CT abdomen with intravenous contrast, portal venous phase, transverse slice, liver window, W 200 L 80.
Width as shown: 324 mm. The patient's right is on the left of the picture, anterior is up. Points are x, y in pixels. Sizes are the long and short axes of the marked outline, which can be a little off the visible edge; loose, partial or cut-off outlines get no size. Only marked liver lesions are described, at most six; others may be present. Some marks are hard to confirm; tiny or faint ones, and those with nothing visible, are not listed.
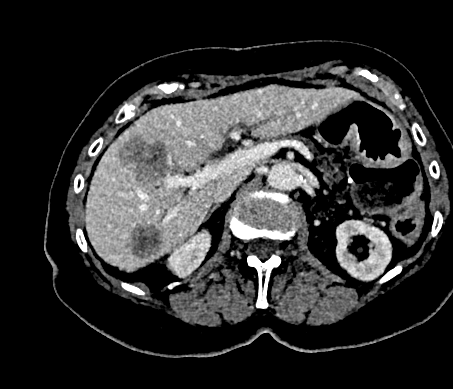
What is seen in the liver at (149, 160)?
Hypoattenuating mass in the right lobe, about 3.9 x 3.4 cm. Its attenuation is about 70 HU; the adjacent liver is about 105 HU.
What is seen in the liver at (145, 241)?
Round hypoattenuating, poorly enhancing focal lesion in the right liver lobe, about 2.5 x 2.4 cm. It is hypoattenuating to the liver parenchyma by about 50 HU (55 versus 105 HU).